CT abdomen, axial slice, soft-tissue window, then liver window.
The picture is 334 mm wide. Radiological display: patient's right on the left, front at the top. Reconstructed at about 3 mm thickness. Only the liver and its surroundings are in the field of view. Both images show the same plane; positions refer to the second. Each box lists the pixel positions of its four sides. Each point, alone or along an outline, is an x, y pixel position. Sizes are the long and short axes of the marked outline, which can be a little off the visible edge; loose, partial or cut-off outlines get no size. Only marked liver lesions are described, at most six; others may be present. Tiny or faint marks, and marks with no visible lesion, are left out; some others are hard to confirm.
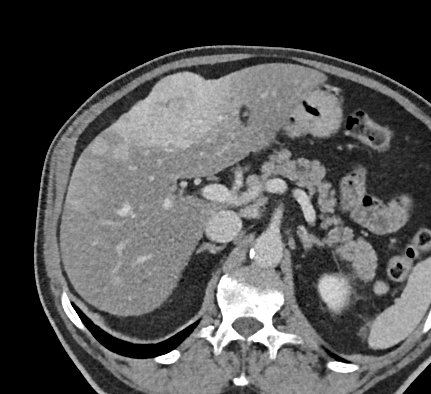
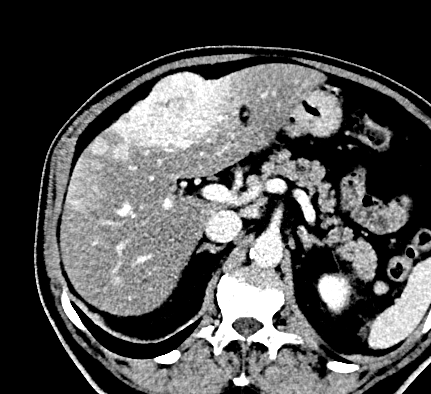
Description: This slice shows two marked liver lesions. (1) Hyperattenuating lesion mainly in the left lobe, subcapsular, at (182, 101). (2) Hyperattenuating lesion in the right hepatic lobe, anteriorly, at (97, 147).
Conclusion: Multiple liver lesions in both lobes.